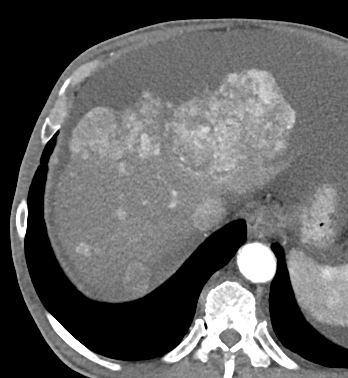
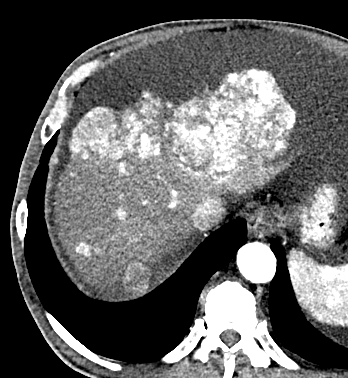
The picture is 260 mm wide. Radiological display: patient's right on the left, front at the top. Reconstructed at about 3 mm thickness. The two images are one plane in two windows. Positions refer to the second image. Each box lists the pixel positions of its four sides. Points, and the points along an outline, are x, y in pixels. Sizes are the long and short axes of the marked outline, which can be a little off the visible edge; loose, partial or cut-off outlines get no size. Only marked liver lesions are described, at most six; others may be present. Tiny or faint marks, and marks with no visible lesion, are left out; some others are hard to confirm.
Abdominal CT, transverse slice, shown in an abdominal window and a narrow liver window.
Findings: Five focal liver lesions are marked on this slice. (1) Lobulated hyperattenuating lesion in the liver, 17.0 x 8.6 cm overall, within left=70, top=69, right=294, bottom=183. (2) Ovoid slightly hyperattenuating lesion, 2.8 x 1.9 cm, in the right lobe, posteriorly, abutting the liver capsule, within left=124, top=262, right=150, bottom=296. (3) Hyperattenuating focal lesion in the liver, at (174, 199). (4) Hyperattenuating lesion, 1.2 x 0.9 cm, in the right hepatic lobe, within left=75, top=244, right=89, bottom=255. (5) 1.0 x 0.9 cm rounded hyperattenuating focal lesion in the right hepatic lobe, within left=115, top=209, right=126, bottom=220. Lesion 1 measures about 80 HU against about 25 HU in the liver around it. Its attenuation is heterogeneous, from about 40 to 130 HU. Its outline is notched, as when neighboring lesions touch.
Conclusion: Five liver lesions in both lobes, the largest 17.0 cm on this slice. All are hyperattenuating to the liver.